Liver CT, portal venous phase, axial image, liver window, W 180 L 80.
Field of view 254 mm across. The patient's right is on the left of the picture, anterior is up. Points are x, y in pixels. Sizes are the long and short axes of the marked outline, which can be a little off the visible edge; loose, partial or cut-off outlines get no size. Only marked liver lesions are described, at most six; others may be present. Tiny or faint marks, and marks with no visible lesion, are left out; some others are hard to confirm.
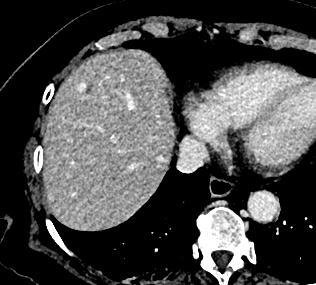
Findings: There is a hyperattenuating focal lesion in the right hepatic lobe, anteriorly. It lies at (81, 87).
Summary: Hyperattenuating focal lesion in the right hepatic lobe.